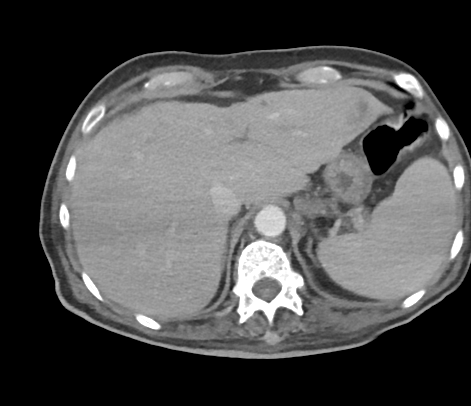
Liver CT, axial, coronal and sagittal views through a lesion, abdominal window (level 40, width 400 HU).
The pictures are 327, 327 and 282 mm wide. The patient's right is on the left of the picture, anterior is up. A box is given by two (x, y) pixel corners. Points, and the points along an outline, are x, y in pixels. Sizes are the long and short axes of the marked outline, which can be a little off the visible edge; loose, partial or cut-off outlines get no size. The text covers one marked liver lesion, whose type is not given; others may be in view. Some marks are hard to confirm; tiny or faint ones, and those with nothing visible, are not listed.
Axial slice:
There is an oval hypoattenuating lesion in the left lobe, measuring about 19 x 11 mm. It measures about 60 HU against about 85 HU in the liver around it. Location on the image: (348, 101)-(368, 126).
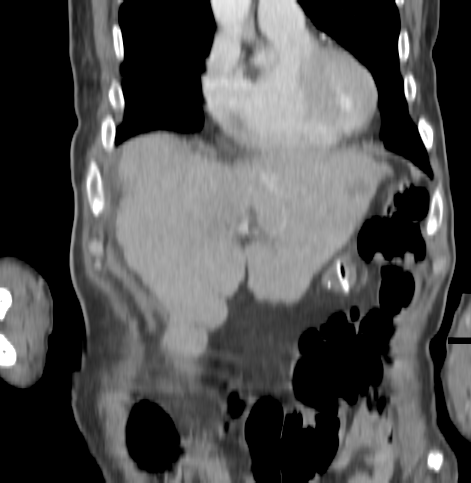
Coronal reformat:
16 x 11 mm. It lies within (346, 180)-(369, 197).
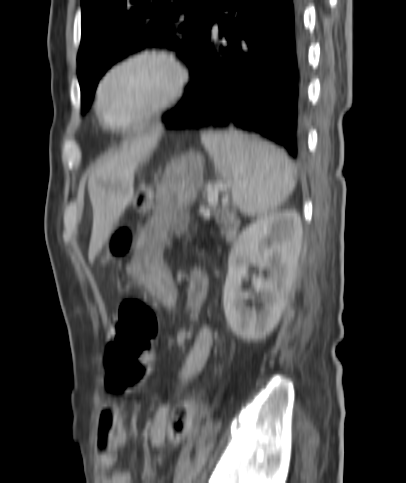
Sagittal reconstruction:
Location on the image: (114, 187).
Summary: Oval hypoattenuating lesion in the left lobe.